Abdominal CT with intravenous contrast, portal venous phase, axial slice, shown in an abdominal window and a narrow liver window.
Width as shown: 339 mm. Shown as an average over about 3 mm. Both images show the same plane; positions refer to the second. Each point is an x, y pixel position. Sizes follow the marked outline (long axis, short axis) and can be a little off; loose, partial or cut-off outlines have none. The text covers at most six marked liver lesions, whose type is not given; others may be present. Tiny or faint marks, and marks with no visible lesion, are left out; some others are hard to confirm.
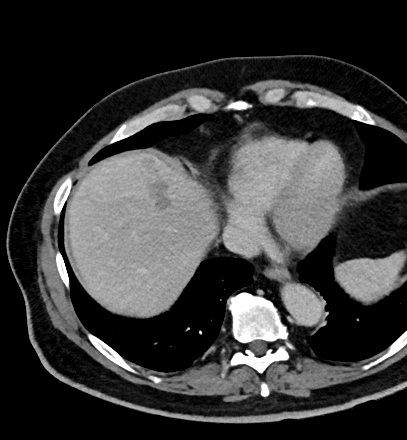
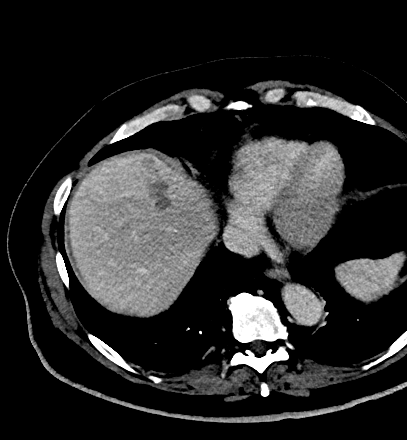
FINDINGS: An ovoid hypoattenuating lesion is seen mostly in the right hepatic lobe. It is larger on the slices below. It is hypoattenuating to the liver parenchyma by about 35 HU (65 versus 100 HU). Position: (158, 190).
IMPRESSION: Ovoid hypoattenuating lesion mostly in the right hepatic lobe.